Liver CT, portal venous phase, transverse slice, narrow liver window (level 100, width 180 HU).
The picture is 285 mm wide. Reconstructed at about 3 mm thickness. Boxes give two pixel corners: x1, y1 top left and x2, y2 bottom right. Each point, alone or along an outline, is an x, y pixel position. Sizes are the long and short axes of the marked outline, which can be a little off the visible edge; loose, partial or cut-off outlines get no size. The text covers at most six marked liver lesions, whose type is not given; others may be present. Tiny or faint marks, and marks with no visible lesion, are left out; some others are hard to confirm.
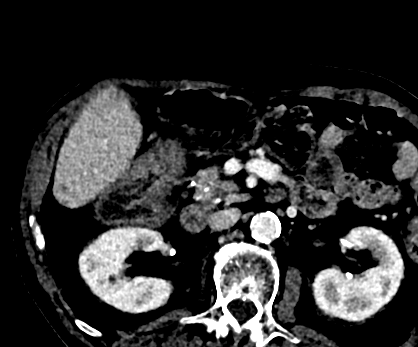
There is a hypoattenuating lesion in the right liver lobe, measuring about 0.6 cm. It is too small to characterize. Location on the image: x1=60 y1=184 x2=66 y2=191.